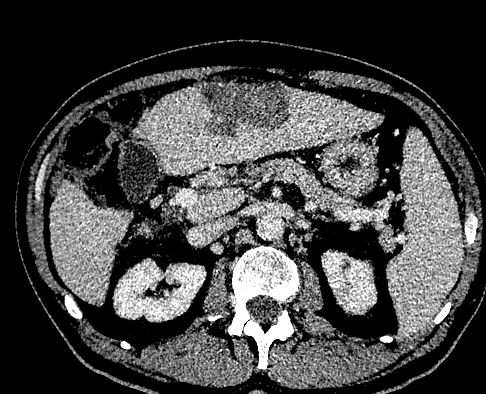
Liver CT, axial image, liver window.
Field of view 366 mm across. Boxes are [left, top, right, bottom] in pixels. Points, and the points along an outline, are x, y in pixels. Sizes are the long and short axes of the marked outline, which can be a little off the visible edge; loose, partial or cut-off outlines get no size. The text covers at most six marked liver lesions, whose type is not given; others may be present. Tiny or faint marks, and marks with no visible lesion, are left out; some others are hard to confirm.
On this image: There is a hypoattenuating lesion in the left hepatic lobe, subcapsular, measuring about 6.9 x 4.7 cm. Its attenuation is about 40 HU; the adjacent liver is about 80 HU. Its bounding box is [202, 77, 288, 136].
Summary: Hypoattenuating lesion in the left hepatic lobe, up to 6.9 cm here.